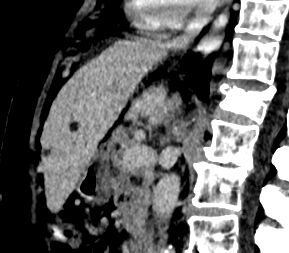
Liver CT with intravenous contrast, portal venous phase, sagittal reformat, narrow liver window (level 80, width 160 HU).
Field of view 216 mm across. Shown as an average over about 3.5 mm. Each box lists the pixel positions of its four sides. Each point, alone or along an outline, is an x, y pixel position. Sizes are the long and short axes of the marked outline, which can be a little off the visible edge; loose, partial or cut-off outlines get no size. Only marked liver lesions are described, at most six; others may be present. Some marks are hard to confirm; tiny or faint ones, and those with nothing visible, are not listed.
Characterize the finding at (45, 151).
Hypoattenuating lesion in the left lobe.
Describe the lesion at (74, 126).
Hypoattenuating focal lesion in the left lobe, about 9 mm. At this size it is too small to characterize.